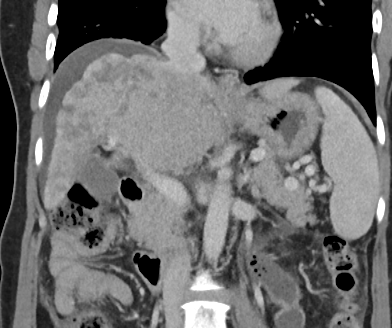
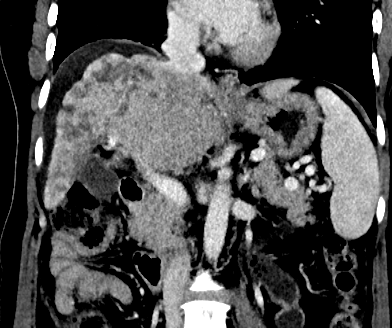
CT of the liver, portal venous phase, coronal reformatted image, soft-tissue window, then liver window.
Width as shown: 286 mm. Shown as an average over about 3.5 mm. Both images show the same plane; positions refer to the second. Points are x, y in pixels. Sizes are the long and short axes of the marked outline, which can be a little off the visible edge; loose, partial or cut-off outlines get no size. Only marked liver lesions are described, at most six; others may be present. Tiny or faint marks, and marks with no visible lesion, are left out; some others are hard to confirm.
On this image: There is a large faintly hypoattenuating mass lesion in the right hepatic lobe. It is hypoattenuating to the liver parenchyma by about 15 HU (80 versus 95 HU). It could be a cluster of lesions or two adjacent lesions that have merged. It lies at (121, 75).
Conclusion: Large faintly hypoattenuating mass lesion in the right hepatic lobe on this plane.